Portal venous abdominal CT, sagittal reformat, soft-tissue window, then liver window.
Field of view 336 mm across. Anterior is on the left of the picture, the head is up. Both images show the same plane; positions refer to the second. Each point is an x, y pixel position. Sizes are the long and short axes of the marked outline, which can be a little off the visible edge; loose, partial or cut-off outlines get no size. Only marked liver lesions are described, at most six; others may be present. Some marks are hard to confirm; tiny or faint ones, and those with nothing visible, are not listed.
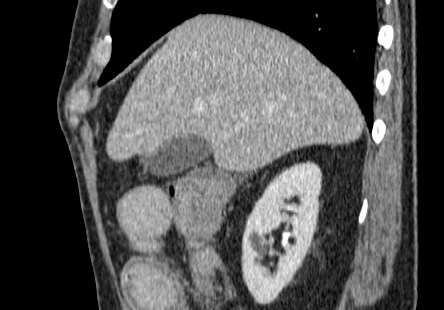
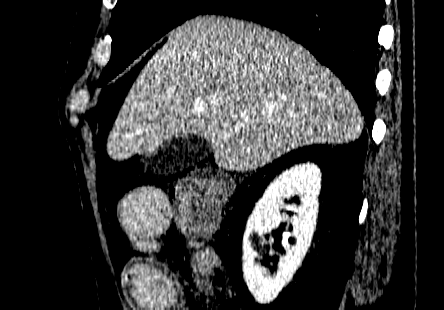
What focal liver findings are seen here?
Rounded hypoattenuating focal lesion in the right liver lobe, about 12 x 12 mm.
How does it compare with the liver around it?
Its attenuation is about 70 HU; the adjacent liver is about 90 HU.
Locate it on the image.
Position: (339, 115).